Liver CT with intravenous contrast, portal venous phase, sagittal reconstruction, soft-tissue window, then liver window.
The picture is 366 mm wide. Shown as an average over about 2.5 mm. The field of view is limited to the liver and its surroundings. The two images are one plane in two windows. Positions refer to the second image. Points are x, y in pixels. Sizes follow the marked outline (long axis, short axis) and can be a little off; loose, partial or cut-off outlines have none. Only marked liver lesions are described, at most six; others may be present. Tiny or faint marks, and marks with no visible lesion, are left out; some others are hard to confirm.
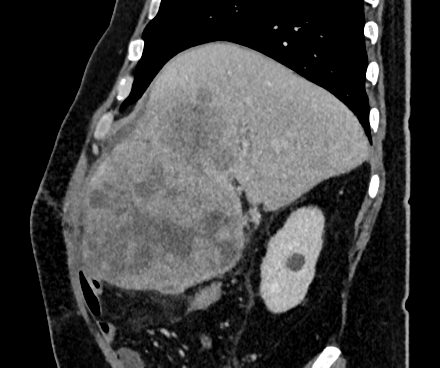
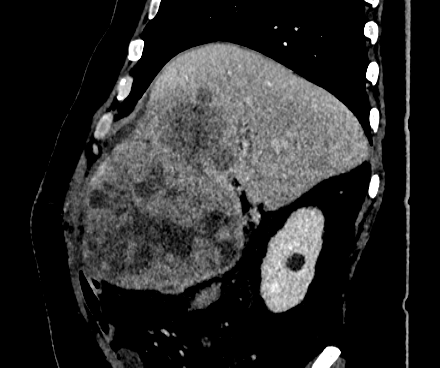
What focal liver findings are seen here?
There is a large hypoattenuating lesion mainly in the right lobe, subcapsular.
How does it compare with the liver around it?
It measures about 60 HU against about 95 HU in the liver around it. It is partially enhancing, ranging from about 20 to 90 HU.
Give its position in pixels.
Location on the image: (158, 223).